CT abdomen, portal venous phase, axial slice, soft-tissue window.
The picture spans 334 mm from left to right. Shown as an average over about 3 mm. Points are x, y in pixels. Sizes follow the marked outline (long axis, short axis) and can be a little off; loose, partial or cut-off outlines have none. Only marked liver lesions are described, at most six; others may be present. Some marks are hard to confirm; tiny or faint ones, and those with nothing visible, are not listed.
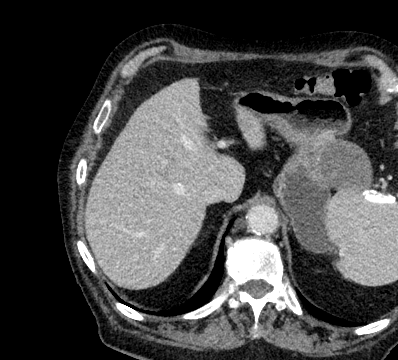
{"findings": "There is a hypoattenuating, poorly enhancing mass lesion in the left hepatic lobe.", "appearance": "It is hypoattenuating to the liver parenchyma by about 60 HU (50 versus 110 HU).", "position": "(340, 164).", "impression": "Hypoattenuating, poorly enhancing mass lesion in the left hepatic lobe on this slice."}